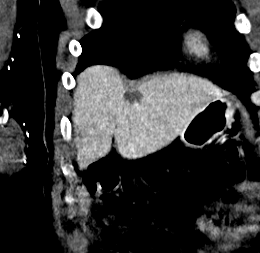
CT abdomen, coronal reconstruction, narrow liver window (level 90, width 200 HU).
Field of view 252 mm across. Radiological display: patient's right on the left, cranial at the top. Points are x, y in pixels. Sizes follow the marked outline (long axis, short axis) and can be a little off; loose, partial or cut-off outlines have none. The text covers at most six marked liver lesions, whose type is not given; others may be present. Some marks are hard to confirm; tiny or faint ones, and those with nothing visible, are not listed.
This plane shows a hypoattenuating lesion in the left lobe, about 1.8 x 1.4 cm. It is hypoattenuating to the liver parenchyma by about 65 HU (60 versus 125 HU). Its margin is well defined.